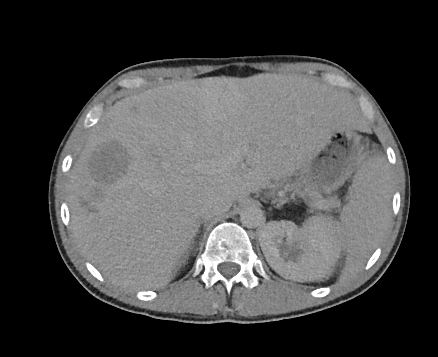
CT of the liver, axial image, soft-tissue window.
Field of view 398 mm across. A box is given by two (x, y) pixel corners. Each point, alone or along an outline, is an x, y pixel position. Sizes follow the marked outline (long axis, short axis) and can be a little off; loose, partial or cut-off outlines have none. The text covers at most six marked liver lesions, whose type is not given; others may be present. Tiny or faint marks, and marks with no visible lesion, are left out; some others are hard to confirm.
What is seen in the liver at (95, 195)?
Hypoattenuating lesion in the right liver lobe. This slice passes near its lower end. It measures about 55 HU against about 75 HU in the liver around it. Its outline is notched, as when neighboring lesions touch.
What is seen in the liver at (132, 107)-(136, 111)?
Hypoattenuating focal lesion in the liver, about 5 mm. It is too small to characterize.
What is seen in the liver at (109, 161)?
Round hypoattenuating lesion in the right lobe. It is larger on the slices above. It measures about 45 HU against about 80 HU in the liver around it.